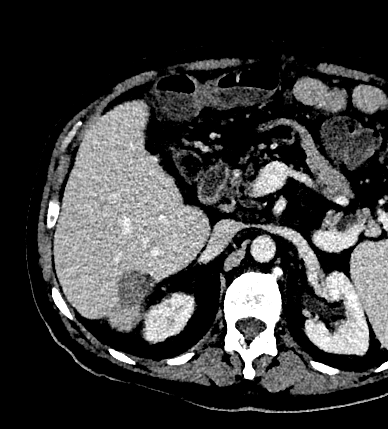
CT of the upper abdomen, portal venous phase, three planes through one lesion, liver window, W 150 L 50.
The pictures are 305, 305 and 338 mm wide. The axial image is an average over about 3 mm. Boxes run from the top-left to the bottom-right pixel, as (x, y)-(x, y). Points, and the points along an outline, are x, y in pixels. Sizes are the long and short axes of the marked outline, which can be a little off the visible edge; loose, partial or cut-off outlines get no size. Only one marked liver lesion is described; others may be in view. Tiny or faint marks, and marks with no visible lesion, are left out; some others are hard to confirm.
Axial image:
This slice shows an ovoid poorly enhancing, hypoattenuating lesion in the right liver lobe, toward the back, about 34 x 26 mm. It is hypoattenuating to the liver parenchyma by about 40 HU (35 versus 75 HU). Its bounding box is (117, 270)-(153, 308).
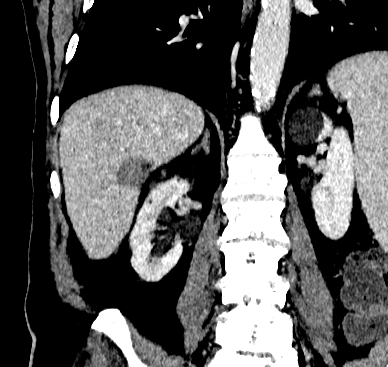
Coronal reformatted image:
32 x 24 mm. Position: (116, 156)-(152, 187).
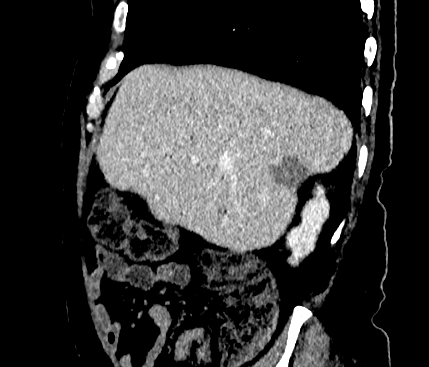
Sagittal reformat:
30 x 25 mm. It lies within (270, 156)-(307, 187).
IMPRESSION: The lesion is 3.1 x 3.1 x 2.5 cm in extent (transverse x anteroposterior x craniocaudal), about 11 mL.